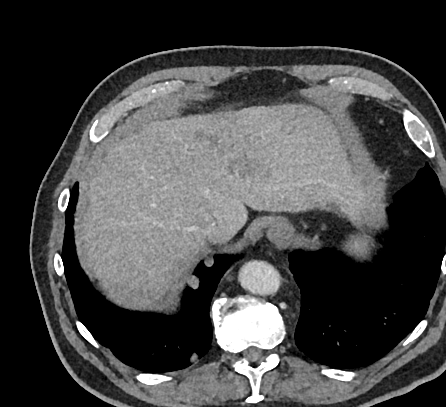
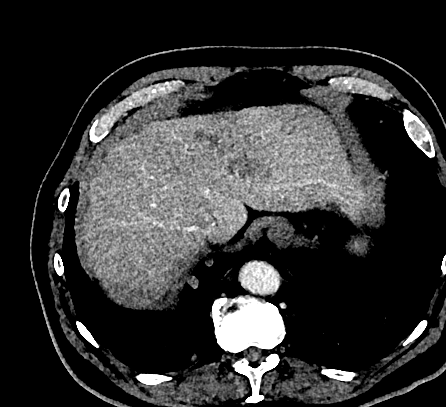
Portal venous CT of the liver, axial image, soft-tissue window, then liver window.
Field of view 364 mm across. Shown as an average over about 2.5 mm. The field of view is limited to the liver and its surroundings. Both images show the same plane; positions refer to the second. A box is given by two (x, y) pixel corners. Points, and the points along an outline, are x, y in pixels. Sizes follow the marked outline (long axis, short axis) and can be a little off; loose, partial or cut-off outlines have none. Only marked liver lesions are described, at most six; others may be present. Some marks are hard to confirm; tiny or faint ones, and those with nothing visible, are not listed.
Findings: This slice shows a large mildly hypoattenuating lesion in the left hepatic lobe. It is hypoattenuating to the liver parenchyma by about 15 HU (70 versus 85 HU). Location on the image: (224, 147).
Conclusion: Large mildly hypoattenuating lesion in the left hepatic lobe on this slice.